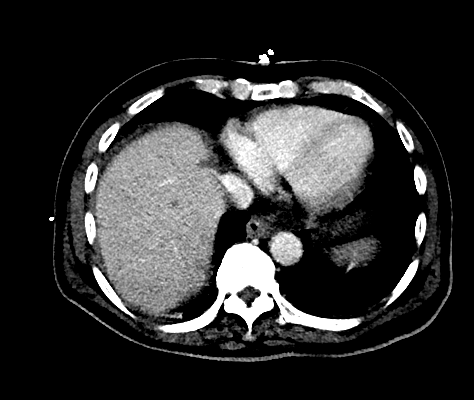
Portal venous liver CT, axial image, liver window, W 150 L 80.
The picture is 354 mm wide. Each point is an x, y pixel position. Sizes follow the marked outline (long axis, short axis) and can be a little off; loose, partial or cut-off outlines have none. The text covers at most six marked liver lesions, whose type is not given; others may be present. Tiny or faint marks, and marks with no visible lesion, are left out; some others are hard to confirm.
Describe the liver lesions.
Hypoattenuating focal lesion in the right hepatic lobe, about 6 mm. At this size it is too small to characterize.
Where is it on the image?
Location on the image: (174, 203).